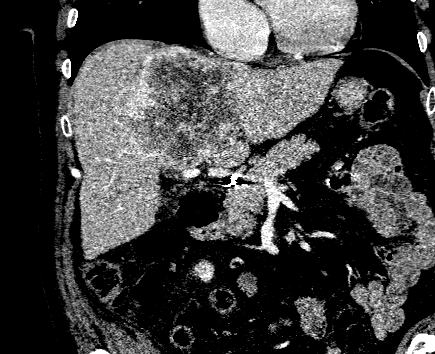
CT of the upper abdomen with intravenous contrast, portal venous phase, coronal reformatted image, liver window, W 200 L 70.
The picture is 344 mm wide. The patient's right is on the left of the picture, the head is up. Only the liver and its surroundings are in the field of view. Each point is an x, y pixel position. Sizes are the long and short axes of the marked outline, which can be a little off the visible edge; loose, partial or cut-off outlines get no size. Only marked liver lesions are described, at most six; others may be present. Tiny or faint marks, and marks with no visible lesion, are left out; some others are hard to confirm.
Large lobulated hypoattenuating lesion in the liver. Its attenuation is about 55 HU; the adjacent liver is about 95 HU. It is partially enhancing, ranging from about 15 to 115 HU. Its outline is notched, as when neighboring lesions touch. It lies at (187, 105).